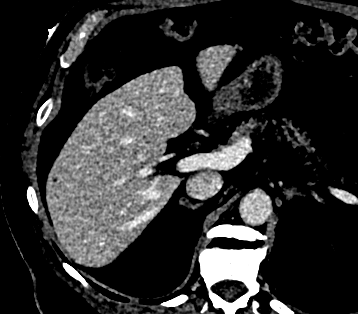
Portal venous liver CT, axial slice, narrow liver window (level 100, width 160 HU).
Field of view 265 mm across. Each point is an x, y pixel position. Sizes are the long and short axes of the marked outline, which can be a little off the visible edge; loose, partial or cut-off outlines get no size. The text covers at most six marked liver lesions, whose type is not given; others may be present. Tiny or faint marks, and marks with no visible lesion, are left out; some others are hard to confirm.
This slice shows a hypoattenuating lesion in the right hepatic lobe, about 0.3 cm. It is too small to characterize. Location on the image: (54, 179).